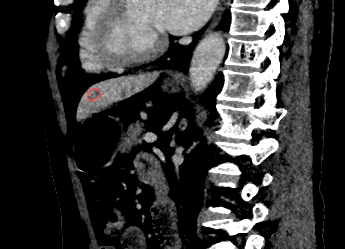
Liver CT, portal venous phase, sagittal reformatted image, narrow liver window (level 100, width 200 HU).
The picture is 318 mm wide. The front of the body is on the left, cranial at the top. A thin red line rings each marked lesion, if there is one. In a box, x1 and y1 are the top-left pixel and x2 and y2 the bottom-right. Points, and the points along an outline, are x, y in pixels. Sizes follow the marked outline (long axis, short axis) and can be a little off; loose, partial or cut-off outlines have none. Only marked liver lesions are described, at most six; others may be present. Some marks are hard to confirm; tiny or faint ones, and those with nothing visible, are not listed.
- Findings: An ovoid hypoattenuating focal lesion is seen in the left liver lobe; it measures about 11 x 9 mm on this plane.
- Appearance: It measures about 85 HU against about 105 HU in the liver around it.
- Impression: Ovoid hypoattenuating focal lesion, 1.1 cm, in the left liver lobe.